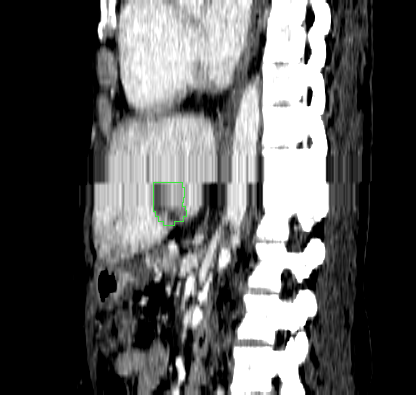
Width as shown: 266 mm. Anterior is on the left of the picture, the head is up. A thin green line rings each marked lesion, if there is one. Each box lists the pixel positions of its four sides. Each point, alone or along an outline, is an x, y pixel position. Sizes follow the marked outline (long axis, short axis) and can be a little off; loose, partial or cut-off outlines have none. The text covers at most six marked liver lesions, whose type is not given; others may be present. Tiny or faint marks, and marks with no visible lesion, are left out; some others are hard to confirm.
Portal venous liver CT, sagittal reformat, liver window, W 180 L 120.
Findings: Hypoattenuating focal lesion in the liver, about 29 by 23 mm. It is hypoattenuating to the liver parenchyma by about 55 HU (120 versus 175 HU). It shows heterogeneous contrast enhancement, from about 80 to 165 HU. It is well defined.
Summary: Hypoattenuating focal lesion in the liver, 2.9 cm on this plane.